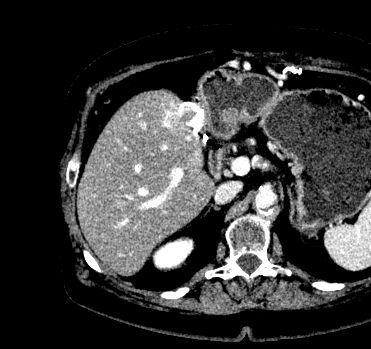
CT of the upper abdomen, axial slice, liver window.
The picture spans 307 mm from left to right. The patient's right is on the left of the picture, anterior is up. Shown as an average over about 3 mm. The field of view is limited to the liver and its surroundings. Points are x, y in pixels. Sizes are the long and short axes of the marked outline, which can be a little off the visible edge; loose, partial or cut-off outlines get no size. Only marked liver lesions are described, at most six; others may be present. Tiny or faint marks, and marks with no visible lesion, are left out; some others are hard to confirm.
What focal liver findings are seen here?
This slice shows a hyperattenuating focal lesion in the liver.
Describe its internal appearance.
Its attenuation is about 135 HU; the adjacent liver is about 85 HU. A markedly hyperattenuating focus of over 300 HU lies within it.
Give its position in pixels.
It lies at (191, 114).